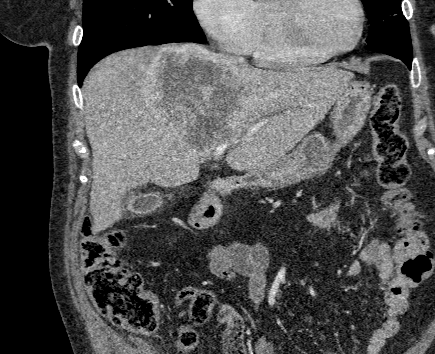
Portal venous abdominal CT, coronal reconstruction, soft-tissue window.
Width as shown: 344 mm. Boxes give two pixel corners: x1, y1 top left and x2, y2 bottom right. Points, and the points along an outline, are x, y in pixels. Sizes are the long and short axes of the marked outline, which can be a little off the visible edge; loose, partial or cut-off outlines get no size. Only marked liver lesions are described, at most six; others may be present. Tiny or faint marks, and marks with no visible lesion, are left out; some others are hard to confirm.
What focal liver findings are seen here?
Large lobulated hypoattenuating mass lesion in the liver.
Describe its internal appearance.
It is hypoattenuating to the liver parenchyma by about 40 HU (50 versus 90 HU). It enhances only in part, measuring from about 10 to 120 HU. Its outline is notched, as when neighboring lesions touch.
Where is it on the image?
It lies at (188, 86).